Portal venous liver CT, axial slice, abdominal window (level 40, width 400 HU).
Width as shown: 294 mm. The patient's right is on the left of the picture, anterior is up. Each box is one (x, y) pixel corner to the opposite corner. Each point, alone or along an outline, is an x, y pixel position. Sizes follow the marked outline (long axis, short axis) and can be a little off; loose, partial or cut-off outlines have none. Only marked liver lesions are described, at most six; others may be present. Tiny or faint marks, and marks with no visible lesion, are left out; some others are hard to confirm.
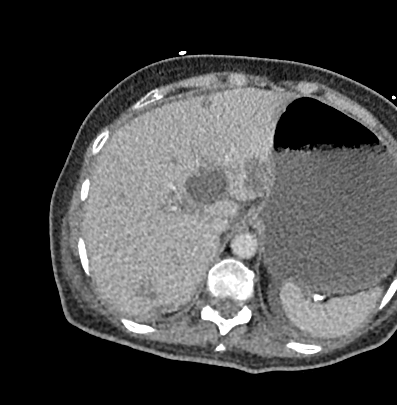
This slice shows at least four marked liver lesions. (1) Hypoattenuating focal lesion, 34 x 29 mm, in the liver, outline 200,168 222,171 227,181 227,188 223,197 211,204 205,205 198,209 188,198 185,183 188,178 195,174. (2) 27 x 20 mm hypoattenuating, poorly enhancing lesion mostly in the left hepatic lobe, outline 252,158 265,162 269,167 270,177 268,183 264,191 258,193 249,190 244,185 244,180 246,177 244,168 245,162. (3) 16 x 13 mm hypoattenuating, poorly enhancing focal lesion in the right liver lobe, posteriorly, outline 147,283 150,283 152,285 156,293 156,296 153,299 145,299 136,294 137,289 142,284. (4) 7 mm hypoattenuating lesion in the left lobe, outline 203,100 208,100 210,102 209,106 204,107 202,105. At this size, lesion 4 is too small to characterize. Lesion 1's attenuation is about 20 HU; the adjacent liver is about 95 HU. It is well defined.